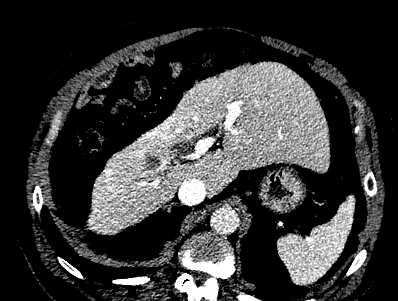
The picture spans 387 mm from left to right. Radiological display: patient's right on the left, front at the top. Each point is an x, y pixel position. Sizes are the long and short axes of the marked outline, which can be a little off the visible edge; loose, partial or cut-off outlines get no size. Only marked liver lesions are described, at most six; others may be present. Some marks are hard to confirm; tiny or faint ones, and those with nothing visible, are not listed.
CT abdomen with intravenous contrast, portal venous phase, axial image, liver window, W 160 L 80.
Findings: This slice shows a hypoattenuating, poorly enhancing focal lesion in the liver. This slice passes near its lower end. It is hypoattenuating to the liver parenchyma by about 55 HU (55 versus 110 HU). It lies at (152, 161).
Summary: Hypoattenuating, poorly enhancing focal lesion in the liver.